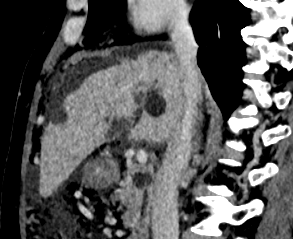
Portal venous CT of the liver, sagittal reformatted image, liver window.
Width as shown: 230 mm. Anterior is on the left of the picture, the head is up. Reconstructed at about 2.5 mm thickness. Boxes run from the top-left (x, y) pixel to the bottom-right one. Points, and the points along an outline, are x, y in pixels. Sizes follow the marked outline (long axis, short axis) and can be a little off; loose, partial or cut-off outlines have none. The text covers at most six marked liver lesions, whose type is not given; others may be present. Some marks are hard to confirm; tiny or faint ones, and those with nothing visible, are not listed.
Two marked liver lesions are seen on this plane. (1) Hypoattenuating focal lesion, in the liver, at (153, 103). (2) Hypoattenuating lesion, 15 x 14 mm, in the left hepatic lobe, outline 58,107 63,108 67,115 66,120 62,124 54,124 50,120 50,112 54,108. Lesion 1 measures about 15 HU against about 95 HU in the liver around it. Its attenuation is heterogeneous, from about 0 to 55 HU. It is well defined.